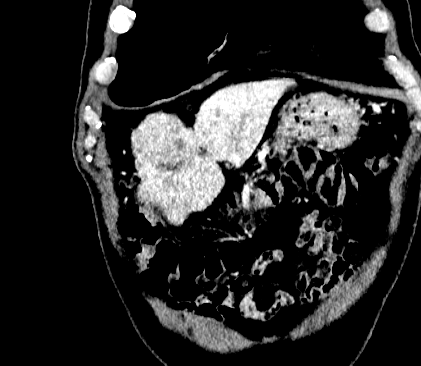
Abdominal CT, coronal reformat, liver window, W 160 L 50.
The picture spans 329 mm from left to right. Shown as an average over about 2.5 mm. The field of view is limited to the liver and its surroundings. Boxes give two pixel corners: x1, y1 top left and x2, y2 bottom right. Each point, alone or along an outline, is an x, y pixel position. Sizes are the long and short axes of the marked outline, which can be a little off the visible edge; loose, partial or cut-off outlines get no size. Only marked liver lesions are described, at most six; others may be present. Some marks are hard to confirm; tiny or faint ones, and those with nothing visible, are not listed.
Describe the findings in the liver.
There are three marked areas on this plane; they are parts of two liver lesions. (1a) Heterogeneous part, in the liver, at (160, 146). (1b) Part, in the left liver lobe, at (235, 135). (2) 8 mm hypoattenuating lesion in the left hepatic lobe, outline 200,147 206,148 207,154 205,156 200,156 198,154. Lesion 2 is too small to characterize.
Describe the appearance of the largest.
Part 1a is heterogeneous, ranging from about 55 to 115 HU. It could be a cluster of lesions or two adjacent lesions that have merged.